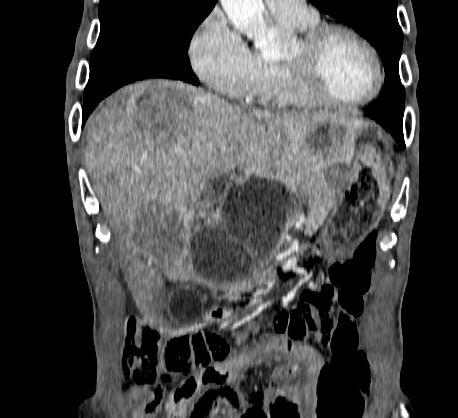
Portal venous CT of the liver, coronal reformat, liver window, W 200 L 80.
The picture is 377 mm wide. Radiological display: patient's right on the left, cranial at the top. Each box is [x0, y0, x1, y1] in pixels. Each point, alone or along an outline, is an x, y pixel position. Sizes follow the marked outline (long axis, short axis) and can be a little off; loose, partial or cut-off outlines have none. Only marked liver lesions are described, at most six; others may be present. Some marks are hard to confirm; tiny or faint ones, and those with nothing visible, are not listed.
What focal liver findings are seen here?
There are four marked areas on this plane; they are parts of three liver lesions. (1a) Hypoattenuating part, 102 by 76 mm, in the liver, within [190, 170, 293, 281]. (2) Round faintly hypoattenuating mass lesion in the liver, at (164, 114). Only its margin lies in this plane. (1b) 56 by 43 mm hypoattenuating part mainly in the right lobe, within [132, 204, 187, 267]. (3) Large lobulated hypoattenuating lesion, in the left hepatic lobe, at (328, 140).
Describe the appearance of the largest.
Part 1a's attenuation is about 30 HU; the adjacent liver is about 85 HU.